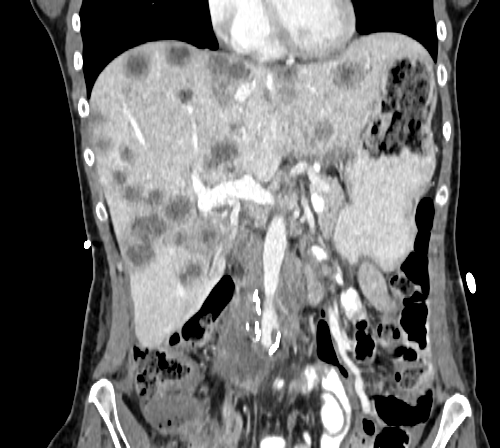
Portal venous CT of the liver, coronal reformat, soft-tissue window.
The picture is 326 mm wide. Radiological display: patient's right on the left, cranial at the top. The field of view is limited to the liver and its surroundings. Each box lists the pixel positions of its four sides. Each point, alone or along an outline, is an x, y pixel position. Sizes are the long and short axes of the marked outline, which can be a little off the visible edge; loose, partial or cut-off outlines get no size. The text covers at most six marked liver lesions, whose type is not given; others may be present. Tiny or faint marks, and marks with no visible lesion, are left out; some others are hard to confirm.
- Findings: This plane shows more than 12 marked liver lesions. (1) Large hypoattenuating mass, mainly in the right lobe, at (159, 220). (2) Hypoattenuating mass lesion in the liver, 36 x 26 mm overall, outline (211, 53) (220, 53) (221, 55) (230, 57) (231, 60) (244, 62) (247, 64) (249, 69) (249, 75) (233, 87) (231, 98) (226, 105) (221, 105) (221, 103) (213, 96) (212, 90) (214, 83) (205, 68) (206, 57). (3a) Ovoid hypoattenuating part, in the liver, at (223, 154). This plane passes near its edge. (4) Round hypoattenuating lesion, 23 x 20 mm, in the liver, outline (341, 62) (361, 62) (363, 64) (365, 75) (361, 82) (354, 87) (354, 89) (339, 89) (339, 87) (333, 82) (333, 71) (337, 64) (340, 64). (5) Round poorly enhancing, hypoattenuating lesion, in the right hepatic lobe, subcapsular, at (136, 64). This plane passes near its edge. (6) Hypoattenuating lesion, 20 x 15 mm, in the liver, subcapsular, outline (170, 44) (185, 44) (186, 46) (189, 46) (195, 53) (193, 59) (186, 63) (185, 66) (171, 66) (165, 56) (166, 48).
- Appearance: Lesion 1's attenuation is about 80 HU; the adjacent liver is about 145 HU. It enhances only in part, measuring from about 30 to 125 HU. Its outline is notched, as when neighboring lesions touch.
- Impression: Multiple liver lesions. All are hypoattenuating to the liver.